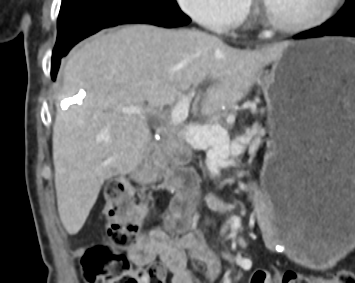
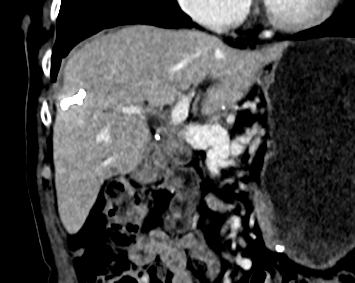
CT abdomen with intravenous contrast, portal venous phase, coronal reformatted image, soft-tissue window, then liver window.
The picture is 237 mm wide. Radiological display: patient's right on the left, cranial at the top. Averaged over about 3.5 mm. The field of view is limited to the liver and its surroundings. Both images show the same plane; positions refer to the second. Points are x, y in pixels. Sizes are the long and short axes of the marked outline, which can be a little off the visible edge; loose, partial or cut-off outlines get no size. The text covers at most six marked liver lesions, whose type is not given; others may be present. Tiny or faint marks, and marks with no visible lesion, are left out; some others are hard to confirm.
There is a markedly hyperattenuating lesion in the right lobe, measuring about 2.2 x 0.8 cm. A markedly hyperattenuating focus of over 1000 HU lies within it.